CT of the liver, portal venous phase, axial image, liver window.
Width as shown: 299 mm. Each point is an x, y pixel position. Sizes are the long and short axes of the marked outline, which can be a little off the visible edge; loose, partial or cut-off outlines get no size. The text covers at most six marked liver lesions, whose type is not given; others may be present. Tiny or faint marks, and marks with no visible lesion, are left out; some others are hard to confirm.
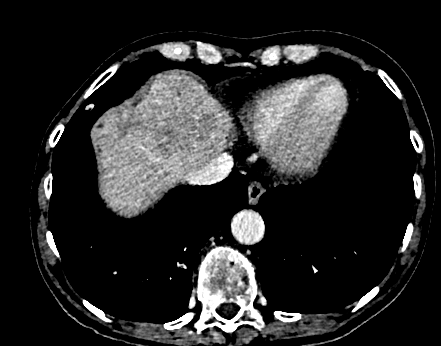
- Findings: Faintly hypoattenuating mass in the liver. It is larger on the slices below.
- Appearance: It is hypoattenuating to the liver parenchyma by about 15 HU (85 versus 100 HU).
- Position: (179, 135).
- Impression: Faintly hypoattenuating mass in the liver.